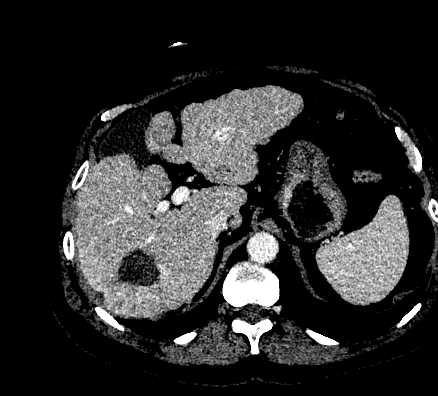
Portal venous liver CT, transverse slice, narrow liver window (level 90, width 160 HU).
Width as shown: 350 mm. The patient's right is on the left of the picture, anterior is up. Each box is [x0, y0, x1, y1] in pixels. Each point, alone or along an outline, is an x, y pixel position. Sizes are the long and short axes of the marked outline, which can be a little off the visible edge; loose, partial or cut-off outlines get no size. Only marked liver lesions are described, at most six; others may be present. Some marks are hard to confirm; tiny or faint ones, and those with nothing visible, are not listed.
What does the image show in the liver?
There is a rounded hypoattenuating lesion in the right liver lobe, toward the back, measuring about 33 x 29 mm.
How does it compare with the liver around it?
It measures about 30 HU against about 105 HU in the liver around it. Its margin is well defined.
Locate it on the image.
Location on the image: [118, 249, 158, 284].